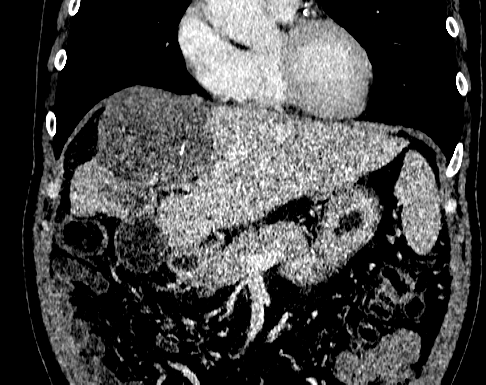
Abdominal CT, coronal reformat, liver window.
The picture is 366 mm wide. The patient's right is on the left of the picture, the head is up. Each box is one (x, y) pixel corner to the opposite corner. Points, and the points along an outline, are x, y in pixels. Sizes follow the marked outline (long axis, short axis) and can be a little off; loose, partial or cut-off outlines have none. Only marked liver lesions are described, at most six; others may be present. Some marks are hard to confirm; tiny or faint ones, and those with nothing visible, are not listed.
- Findings: Large hypoattenuating mass lesion mainly in the right lobe.
- Appearance: It is hypoattenuating to the liver parenchyma by about 30 HU (40 versus 70 HU).
- Position: (162, 137).
- Impression: Large hypoattenuating mass lesion mainly in the right lobe on this plane.